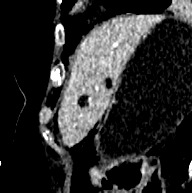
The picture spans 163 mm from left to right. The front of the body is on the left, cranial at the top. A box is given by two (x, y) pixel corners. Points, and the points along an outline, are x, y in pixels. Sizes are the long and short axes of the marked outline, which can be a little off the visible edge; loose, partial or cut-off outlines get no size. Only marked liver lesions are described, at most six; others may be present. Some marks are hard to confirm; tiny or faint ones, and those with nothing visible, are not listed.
Liver CT, sagittal reformat, liver window, W 150 L 90.
This plane shows two marked liver lesions. (1) Rounded hypoattenuating lesion, 11 x 10 mm, in the liver, within (78, 96)-(89, 107). (2) Hypoattenuating lesion, 9 x 7 mm, in the liver, within (105, 78)-(111, 87). Lesion 1 is hypoattenuating to the liver parenchyma by about 95 HU (20 versus 115 HU). It is well circumscribed.